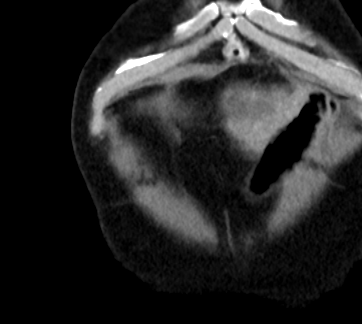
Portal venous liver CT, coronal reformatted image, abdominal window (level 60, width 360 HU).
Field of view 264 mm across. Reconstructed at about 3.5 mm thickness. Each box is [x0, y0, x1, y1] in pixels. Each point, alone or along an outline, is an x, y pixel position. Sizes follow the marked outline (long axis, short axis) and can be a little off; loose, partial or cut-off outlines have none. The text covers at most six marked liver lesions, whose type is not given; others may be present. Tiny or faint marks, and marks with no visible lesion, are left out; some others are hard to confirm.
This plane shows a lobulated mass lesion in the left lobe. It is partially enhancing, ranging from about 30 to 80 HU. Its outline is notched, as when neighboring lesions touch. Location on the image: (259, 109).